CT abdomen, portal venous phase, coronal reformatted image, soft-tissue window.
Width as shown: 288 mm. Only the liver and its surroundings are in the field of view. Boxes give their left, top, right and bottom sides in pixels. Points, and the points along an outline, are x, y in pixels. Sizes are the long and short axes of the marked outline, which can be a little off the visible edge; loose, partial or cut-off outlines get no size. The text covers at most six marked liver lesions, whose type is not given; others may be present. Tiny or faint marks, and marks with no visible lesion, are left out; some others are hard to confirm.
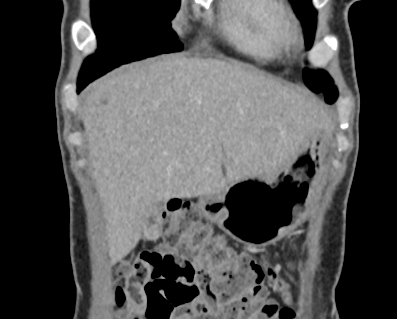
Description: This plane shows a hypoattenuating lesion in the liver, about 0.7 cm. Location on the image: left=99, top=98, right=107, bottom=105.
IMPRESSION: Hypoattenuating lesion in the liver, up to 7 mm here.